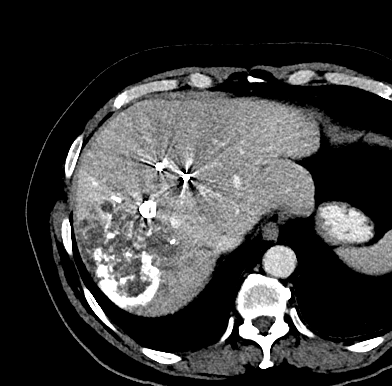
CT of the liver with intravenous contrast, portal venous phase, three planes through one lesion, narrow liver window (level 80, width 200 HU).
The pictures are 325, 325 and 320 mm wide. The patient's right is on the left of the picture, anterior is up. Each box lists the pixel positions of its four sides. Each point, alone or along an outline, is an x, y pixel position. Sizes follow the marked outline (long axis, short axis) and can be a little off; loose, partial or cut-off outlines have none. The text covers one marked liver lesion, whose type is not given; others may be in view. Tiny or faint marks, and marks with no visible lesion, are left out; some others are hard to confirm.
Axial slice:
There is a large heterogeneous mass lesion in the right liver lobe. It contains markedly hyperattenuating material (over 300 HU) at (107, 286). Position: (138, 269).
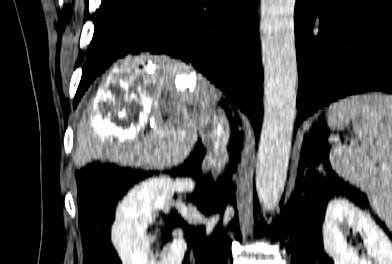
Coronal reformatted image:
Location on the image: (131, 100).
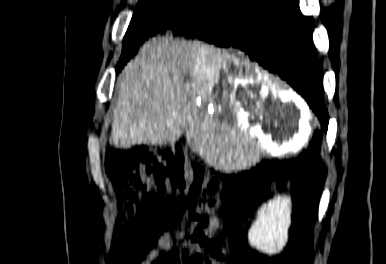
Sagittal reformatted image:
It lies at (245, 96).
Summary: Large heterogeneous mass lesion in the right liver lobe.